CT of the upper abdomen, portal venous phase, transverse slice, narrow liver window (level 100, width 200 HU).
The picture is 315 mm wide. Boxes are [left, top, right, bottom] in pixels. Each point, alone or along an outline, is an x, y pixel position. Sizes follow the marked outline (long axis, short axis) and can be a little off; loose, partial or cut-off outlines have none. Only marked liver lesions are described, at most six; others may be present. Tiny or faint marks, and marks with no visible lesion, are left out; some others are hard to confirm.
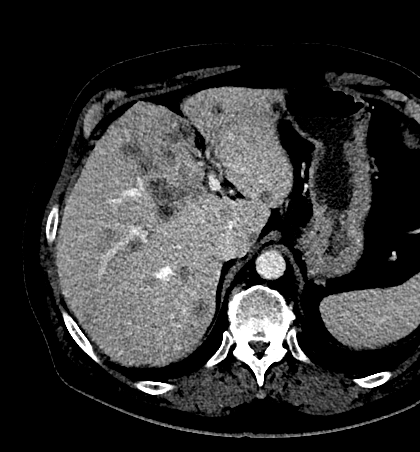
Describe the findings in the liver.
At least eight marked liver lesions are seen on this slice. (1) Large hypoattenuating lesion, in the liver, at (171, 187). (2) 11 by 10 mm hypoattenuating focal lesion in the right hepatic lobe, toward the back, within [194, 301, 207, 315]. (3) 11 by 9 mm hypoattenuating lesion in the right lobe, within [128, 239, 141, 250]. (4) 10 by 9 mm rounded hypoattenuating focal lesion in the left liver lobe, within [259, 191, 271, 202]. (5) Poorly enhancing, hypoattenuating focal lesion, 10 by 8 mm, in the left liver lobe, within [211, 104, 223, 114]. (6) 10 by 8 mm hypoattenuating lesion in the right hepatic lobe, within [179, 267, 188, 279].
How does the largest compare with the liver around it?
Lesion 1 measures about 85 HU against about 110 HU in the liver around it. It enhances unevenly, from about 50 to 110 HU. Its outline is notched, as when neighboring lesions touch.